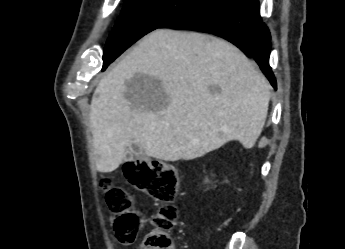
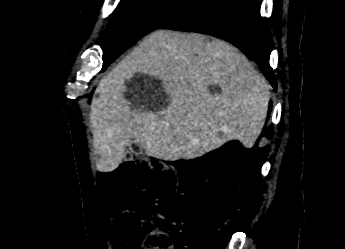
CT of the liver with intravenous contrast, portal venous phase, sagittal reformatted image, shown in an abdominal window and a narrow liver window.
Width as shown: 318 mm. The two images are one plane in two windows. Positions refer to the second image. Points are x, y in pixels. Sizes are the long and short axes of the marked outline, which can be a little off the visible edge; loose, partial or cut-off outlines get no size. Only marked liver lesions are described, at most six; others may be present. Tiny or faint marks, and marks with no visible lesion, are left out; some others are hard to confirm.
Five marked liver lesions are seen on this plane. (1) 4.6 x 3.7 cm hypoattenuating, poorly enhancing mass lesion in the right hepatic lobe, at (146, 93). (2) 1.3 x 1.0 cm ovoid hypoattenuating, poorly enhancing lesion in the right lobe, at (213, 89). (3) 0.7 cm hypoattenuating focal lesion in the right liver lobe, toward the back, at (221, 134). (4) 0.6 x 0.4 cm hypoattenuating focal lesion in the right hepatic lobe, toward the front, at (96, 156). (5) Hypoattenuating focal lesion, in the right hepatic lobe, at (210, 39). At this size, lesions 3 and 4 are too small to characterize. Lesion 1's attenuation is about 45 HU; the adjacent liver is about 105 HU. It is well defined.